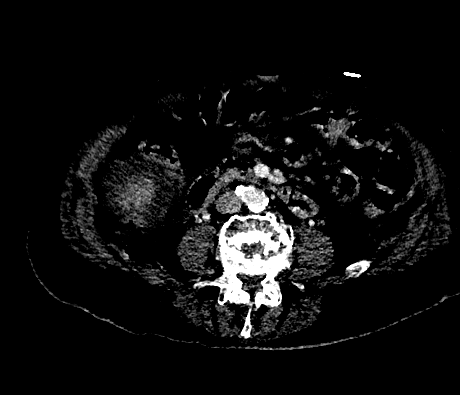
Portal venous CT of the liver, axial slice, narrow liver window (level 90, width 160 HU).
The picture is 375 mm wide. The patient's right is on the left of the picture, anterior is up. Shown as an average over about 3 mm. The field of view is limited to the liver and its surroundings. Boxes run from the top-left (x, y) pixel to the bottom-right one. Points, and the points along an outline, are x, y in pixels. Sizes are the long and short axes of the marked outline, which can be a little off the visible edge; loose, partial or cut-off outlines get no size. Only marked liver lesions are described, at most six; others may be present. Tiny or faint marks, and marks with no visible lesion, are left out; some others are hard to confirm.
- Findings: There is a mass in the right liver lobe. It is larger on the slices above.
- Appearance: It is partially enhancing, ranging from about 10 to 80 HU.
- Position: (131, 184).
- Impression: Mass in the right liver lobe.